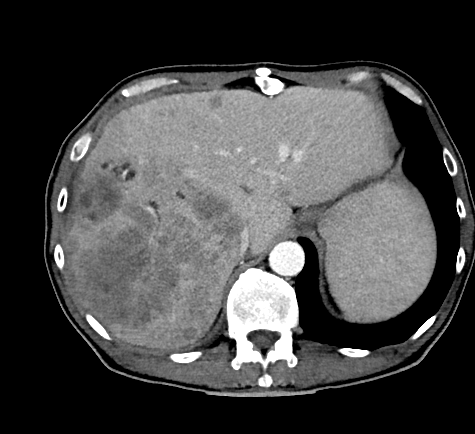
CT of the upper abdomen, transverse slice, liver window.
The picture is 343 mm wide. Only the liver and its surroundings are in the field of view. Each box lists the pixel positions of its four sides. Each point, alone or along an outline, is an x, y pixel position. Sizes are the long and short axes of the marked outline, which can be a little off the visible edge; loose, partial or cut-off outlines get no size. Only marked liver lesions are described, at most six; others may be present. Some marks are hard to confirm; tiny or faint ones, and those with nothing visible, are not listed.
- Findings: This slice shows at least three marked liver lesions. (1) Large hypoattenuating mass mostly in the right hepatic lobe, at (132, 277). (2) 10 by 9 mm rounded hypoattenuating lesion in the left lobe, within left=210, top=95, right=221, bottom=107. (3) 7 mm mildly hypoattenuating lesion in the right hepatic lobe, within left=185, top=329, right=193, bottom=337. At this size, lesion 3 is too small to characterize.
- Appearance: Lesion 1 measures about 60 HU against about 80 HU in the liver around it. Its outline is notched, as when neighboring lesions touch.
- Impression: Multiple liver lesions in both lobes. All are hypoattenuating to the liver.